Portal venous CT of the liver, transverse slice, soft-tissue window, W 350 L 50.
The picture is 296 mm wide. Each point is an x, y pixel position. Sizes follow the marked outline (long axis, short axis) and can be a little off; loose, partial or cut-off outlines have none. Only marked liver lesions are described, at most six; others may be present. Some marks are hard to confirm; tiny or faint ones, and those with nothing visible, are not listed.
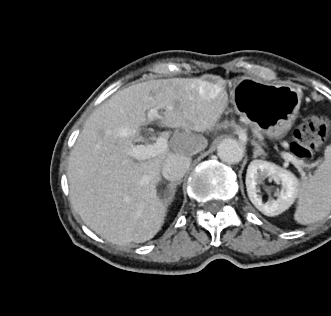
{"findings": "This slice shows six marked liver lesions. (1) 32 by 19 mm hypoattenuating lesion in the liver, at (183, 143). (2) Hyperattenuating focal lesion in the left lobe, at (206, 90). (3) Ovoid hypoattenuating lesion, 12 by 7 mm, in the left hepatic lobe, subcapsular, at (211, 79). (4) Hypoattenuating lesion, 7 mm, in the liver, at (176, 104). (5) 7 mm hypoattenuating lesion in the right lobe, at (101, 133). (6) Hypoattenuating lesion, 6 mm, in the liver, at (152, 93). At this size, lesions 4, 5 and 6 are too small to characterize.", "appearance": "Lesion 1's attenuation is about 75 HU; the adjacent liver is about 105 HU.", "impression": "Six liver lesions in both lobes, the largest 3.2 cm on this slice."}